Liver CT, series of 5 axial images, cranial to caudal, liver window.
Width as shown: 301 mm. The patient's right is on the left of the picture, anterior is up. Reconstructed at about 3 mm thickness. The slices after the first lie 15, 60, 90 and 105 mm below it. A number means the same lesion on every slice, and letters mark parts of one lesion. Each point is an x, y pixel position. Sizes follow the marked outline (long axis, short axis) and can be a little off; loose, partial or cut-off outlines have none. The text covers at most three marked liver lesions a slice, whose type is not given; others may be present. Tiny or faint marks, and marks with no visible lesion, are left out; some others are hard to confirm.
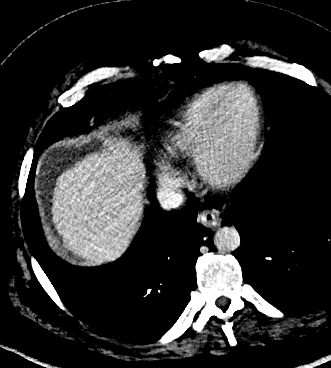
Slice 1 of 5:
No liver lesion is outlined on this slice.
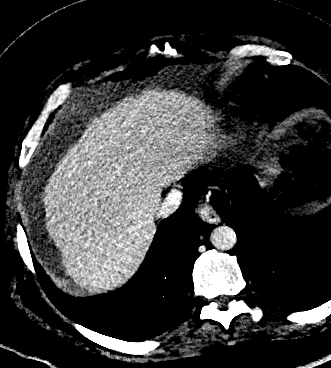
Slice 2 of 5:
No marked lesion here.
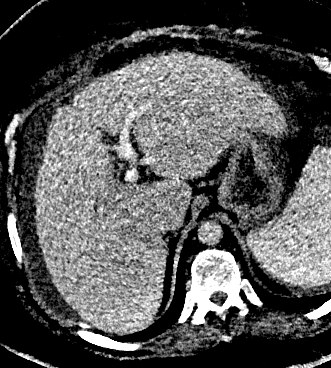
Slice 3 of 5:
No marked lesion here.
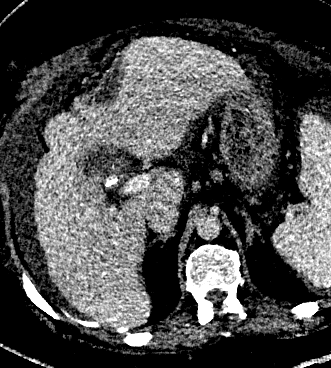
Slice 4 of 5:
No liver lesion is outlined on this slice.
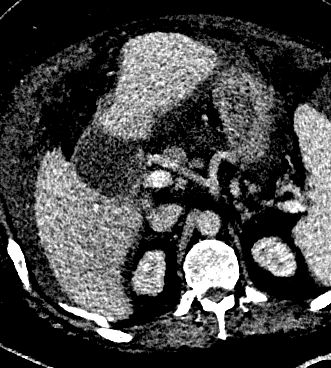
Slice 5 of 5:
No marked lesion here.
Impression: No liver lesion was marked on any slice.